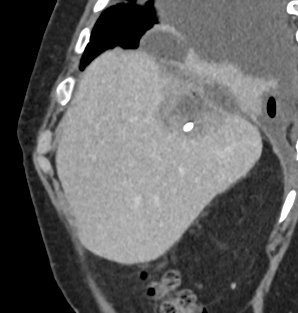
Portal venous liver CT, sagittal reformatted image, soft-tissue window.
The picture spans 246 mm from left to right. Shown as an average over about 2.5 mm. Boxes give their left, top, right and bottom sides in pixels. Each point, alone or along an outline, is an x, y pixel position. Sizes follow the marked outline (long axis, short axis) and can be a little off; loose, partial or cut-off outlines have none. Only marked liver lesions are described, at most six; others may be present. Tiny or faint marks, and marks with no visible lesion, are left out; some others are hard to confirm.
FINDINGS: This plane shows a large hypoattenuating lesion in the right lobe. It measures about 60 HU against about 105 HU in the liver around it. Its attenuation is heterogeneous, from about 20 to 90 HU. It contains markedly hyperattenuating material (over 1000 HU) at (187, 127). Location on the image: (192, 106).
Summary: Large hypoattenuating lesion in the right lobe on this plane.